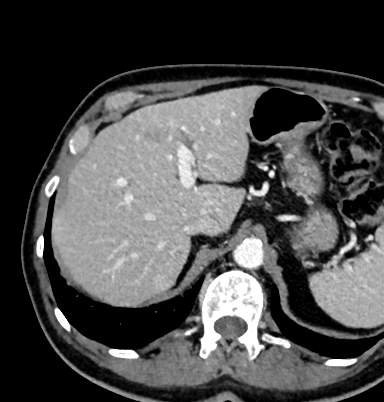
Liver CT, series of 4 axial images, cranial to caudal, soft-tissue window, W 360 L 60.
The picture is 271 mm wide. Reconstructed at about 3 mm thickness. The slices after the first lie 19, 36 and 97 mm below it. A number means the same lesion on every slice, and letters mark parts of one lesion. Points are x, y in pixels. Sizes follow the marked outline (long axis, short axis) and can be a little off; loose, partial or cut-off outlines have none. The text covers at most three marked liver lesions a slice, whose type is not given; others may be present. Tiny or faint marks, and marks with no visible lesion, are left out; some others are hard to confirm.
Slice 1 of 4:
(1) Hypoattenuating lesion in the liver. It is hypoattenuating to the liver parenchyma by about 25 HU (95 versus 120 HU). It lies at (157, 135).
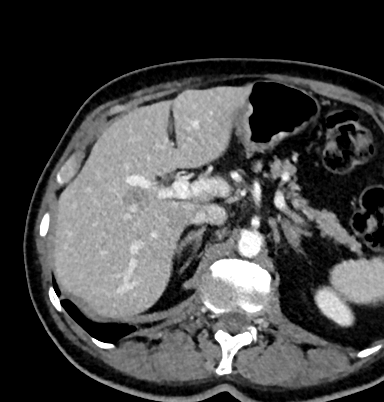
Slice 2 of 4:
Two focal liver lesions are marked on this slice. (2) 19 x 15 mm hypoattenuating lesion in the right liver lobe, at (135, 196). (3) Rounded faintly hypoattenuating lesion in the liver, at (177, 218). This slice passes near its upper end. Lesion 2's attenuation is about 85 HU; the adjacent liver is about 115 HU.
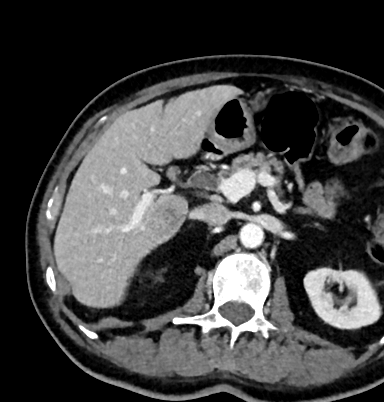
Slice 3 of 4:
(3) This slice shows a hypoattenuating lesion mainly in the right lobe, about 26 x 21 mm. It measures about 90 HU against about 120 HU in the liver around it. It is heterogeneous, ranging from about 55 to 115 HU.
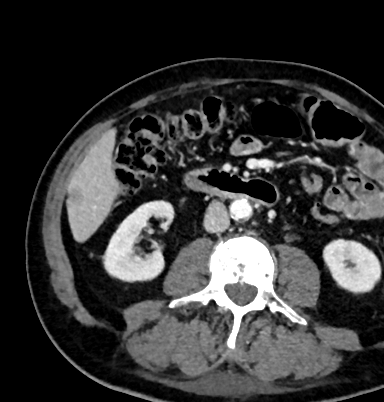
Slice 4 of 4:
(4) There is a rounded hypoattenuating lesion in the right hepatic lobe, measuring about 11 x 11 mm. Its attenuation is about 85 HU; the adjacent liver is about 120 HU. Location on the image: (75, 196).
IMPRESSION: Four liver lesions are marked in the scan. The largest is 2.7 x 2.6 x 4.0 cm in extent (transverse x anteroposterior x craniocaudal), about 9.2 mL.